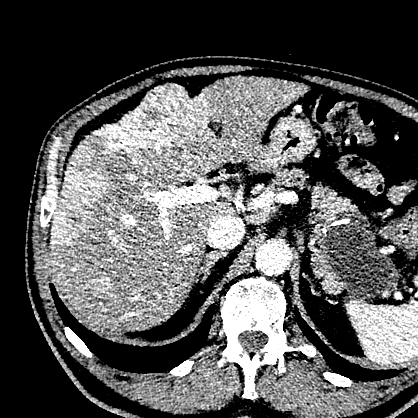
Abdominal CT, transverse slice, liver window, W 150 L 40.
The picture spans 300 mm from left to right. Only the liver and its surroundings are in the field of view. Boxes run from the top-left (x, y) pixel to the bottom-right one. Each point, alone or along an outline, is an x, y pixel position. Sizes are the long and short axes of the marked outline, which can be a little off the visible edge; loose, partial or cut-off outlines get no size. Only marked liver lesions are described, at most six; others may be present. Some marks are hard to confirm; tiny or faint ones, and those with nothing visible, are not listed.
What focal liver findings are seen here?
This slice shows a hypoattenuating lesion in the right hepatic lobe.
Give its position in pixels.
Position: (76, 219).